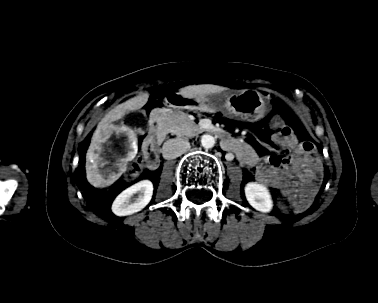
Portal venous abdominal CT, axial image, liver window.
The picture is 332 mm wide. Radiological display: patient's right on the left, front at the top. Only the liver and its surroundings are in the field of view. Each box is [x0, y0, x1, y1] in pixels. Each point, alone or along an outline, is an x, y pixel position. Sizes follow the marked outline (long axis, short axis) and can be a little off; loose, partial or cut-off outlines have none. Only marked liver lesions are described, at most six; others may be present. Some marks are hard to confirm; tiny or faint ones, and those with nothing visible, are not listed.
{"findings": "There is an oval hypoattenuating lesion in the right hepatic lobe, measuring about 4.9 x 3.7 cm.", "appearance": "Its attenuation is about 70 HU; the adjacent liver is about 110 HU. It is partially enhancing, ranging from about 30 to 120 HU.", "position": "Its bounding box is [94, 125, 135, 178].", "impression": "Oval hypoattenuating lesion in the right hepatic lobe, 4.9 cm on this slice."}